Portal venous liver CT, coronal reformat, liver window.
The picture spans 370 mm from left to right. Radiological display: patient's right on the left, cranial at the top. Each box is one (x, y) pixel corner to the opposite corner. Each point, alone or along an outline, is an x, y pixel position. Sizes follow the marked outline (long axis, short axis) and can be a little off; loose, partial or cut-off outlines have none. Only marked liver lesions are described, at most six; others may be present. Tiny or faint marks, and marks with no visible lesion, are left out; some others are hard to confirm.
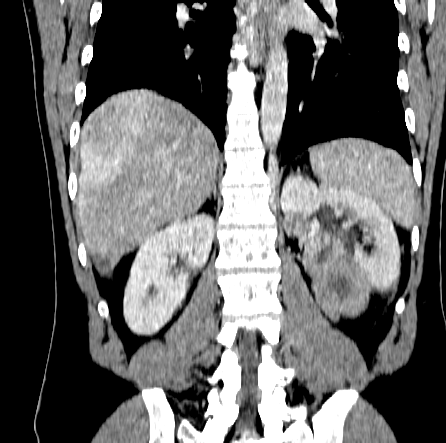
This plane shows at least two marked liver lesions. (1) Large lesion in the right liver lobe, at (108, 144). This plane passes near its edge. (2) 18 x 13 mm ovoid hypoattenuating, poorly enhancing lesion in the right liver lobe, abutting the liver capsule, within (94, 253) to (111, 271).